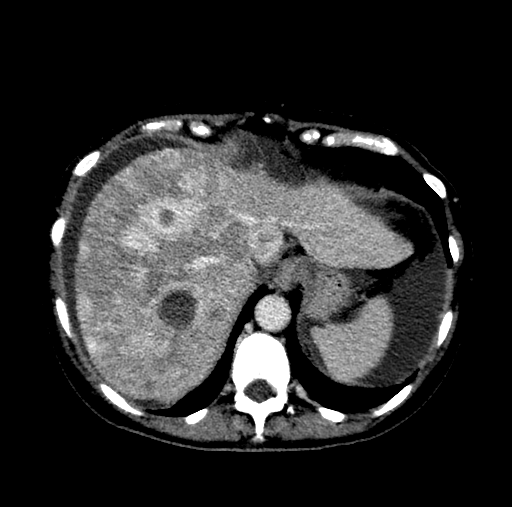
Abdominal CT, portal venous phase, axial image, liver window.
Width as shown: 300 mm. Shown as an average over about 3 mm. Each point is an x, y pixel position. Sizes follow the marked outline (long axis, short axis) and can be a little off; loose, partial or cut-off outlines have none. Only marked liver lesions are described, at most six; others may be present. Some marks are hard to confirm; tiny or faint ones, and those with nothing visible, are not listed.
This slice shows at least five marked liver lesions. (1) Lobulated faintly hypoattenuating mass, in the liver, at (158, 178). (2) 2.4 x 2.4 cm round hypoattenuating focal lesion mainly in the right lobe, at (177, 310). (3) Hypoattenuating focal lesion, in the liver, at (163, 217). (4) 0.6 cm hypoattenuating focal lesion in the liver, at (216, 313). (5) Hypoattenuating lesion, in the right liver lobe, at (149, 385). Lesion 1 is hypoattenuating to the liver parenchyma by about 10 HU (85 versus 95 HU). It could be a cluster of lesions or two adjacent lesions that have merged.